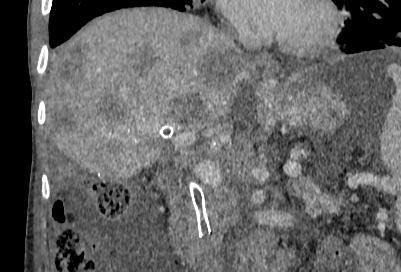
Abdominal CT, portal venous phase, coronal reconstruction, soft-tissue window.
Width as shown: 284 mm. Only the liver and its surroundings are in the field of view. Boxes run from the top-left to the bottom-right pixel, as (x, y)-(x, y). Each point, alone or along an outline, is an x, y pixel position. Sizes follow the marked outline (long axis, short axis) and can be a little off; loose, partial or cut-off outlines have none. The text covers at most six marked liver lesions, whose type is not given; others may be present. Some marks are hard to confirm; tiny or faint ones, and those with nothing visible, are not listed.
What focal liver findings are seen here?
There are seven marked areas on this plane; they are parts of two liver lesions. (1a) 36 x 31 mm rounded poorly enhancing, hypoattenuating part in the liver, within (198, 41)-(245, 88). (1b) 31 x 28 mm hypoattenuating part in the liver, within (169, 92)-(210, 129). (1c) 25 x 22 mm poorly enhancing, hypoattenuating part in the right liver lobe, within (97, 92)-(129, 123). (2a) Ovoid hypoattenuating part, 29 x 18 mm, in the right hepatic lobe, within (59, 44)-(87, 84). (2b) 23 x 22 mm rounded hypoattenuating part in the right lobe, within (48, 107)-(77, 135). (1d) Hypoattenuating, poorly enhancing part, 21 x 18 mm, in the right hepatic lobe, within (131, 47)-(157, 75).
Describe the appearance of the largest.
Part 1a measures about 40 HU against about 75 HU in the liver around it.